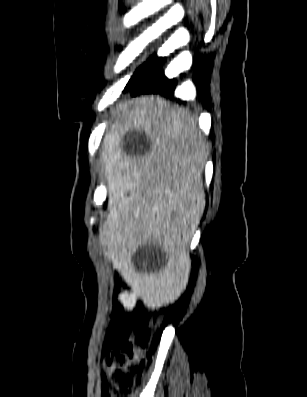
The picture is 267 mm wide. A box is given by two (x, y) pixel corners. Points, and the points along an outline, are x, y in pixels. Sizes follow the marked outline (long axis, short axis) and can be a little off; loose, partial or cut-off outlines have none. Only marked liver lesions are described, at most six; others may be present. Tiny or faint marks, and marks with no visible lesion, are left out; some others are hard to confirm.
Abdominal CT, portal venous phase, sagittal reformat, narrow liver window (level 80, width 200 HU).
On this image: This plane shows two marked liver lesions. (1) 3.2 x 3.0 cm poorly enhancing, hypoattenuating mass in the right lobe, within (131, 242)-(167, 275). (2) 2.8 x 2.6 cm rounded hypoattenuating, poorly enhancing lesion in the right lobe, within (121, 128)-(151, 154). Lesion 1 is hypoattenuating to the liver parenchyma by about 65 HU (35 versus 100 HU).
IMPRESSION: Multiple liver lesions in the right lobe, up to 3.2 cm here.